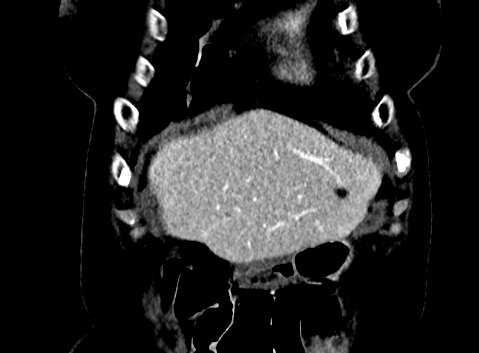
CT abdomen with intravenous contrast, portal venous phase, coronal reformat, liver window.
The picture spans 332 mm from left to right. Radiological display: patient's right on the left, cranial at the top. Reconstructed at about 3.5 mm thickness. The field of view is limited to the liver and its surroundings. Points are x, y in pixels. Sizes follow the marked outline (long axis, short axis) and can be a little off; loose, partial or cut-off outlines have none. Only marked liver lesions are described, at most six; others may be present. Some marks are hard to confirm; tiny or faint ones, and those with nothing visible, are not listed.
A rounded hypoattenuating lesion is seen in the left liver lobe; it measures about 10 by 8 mm on this plane. Its attenuation is about 20 HU; the adjacent liver is about 110 HU. It is well circumscribed. Location on the image: (341, 192).